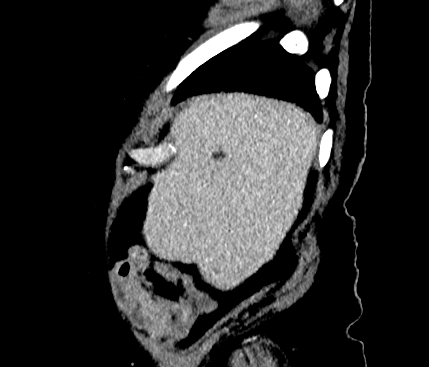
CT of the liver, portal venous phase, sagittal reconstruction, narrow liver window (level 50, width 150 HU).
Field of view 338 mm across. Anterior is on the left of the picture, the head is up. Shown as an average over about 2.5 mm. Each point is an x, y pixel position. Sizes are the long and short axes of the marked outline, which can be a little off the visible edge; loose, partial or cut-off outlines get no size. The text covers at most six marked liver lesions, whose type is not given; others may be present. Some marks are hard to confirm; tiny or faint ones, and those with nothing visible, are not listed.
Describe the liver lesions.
A hypoattenuating lesion is seen in the right liver lobe; it measures about 11 by 9 mm on this plane.
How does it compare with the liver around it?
It measures about 15 HU against about 75 HU in the liver around it. It is well defined.
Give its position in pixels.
It lies at (219, 155).